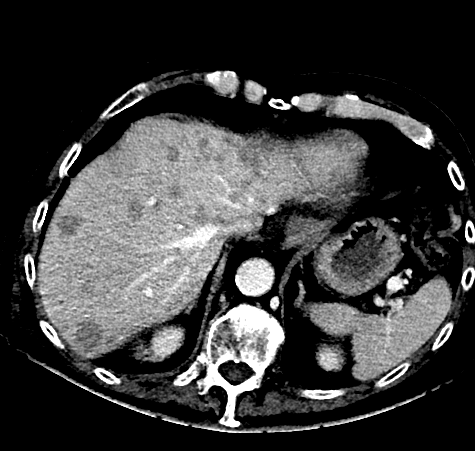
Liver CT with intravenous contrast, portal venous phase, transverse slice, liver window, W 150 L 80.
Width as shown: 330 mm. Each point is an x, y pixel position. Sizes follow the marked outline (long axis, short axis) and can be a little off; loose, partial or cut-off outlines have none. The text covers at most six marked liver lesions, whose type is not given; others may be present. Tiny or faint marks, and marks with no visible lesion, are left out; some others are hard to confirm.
- Findings: This slice shows at least six marked liver lesions. (1) Mildly hypoattenuating lesion in the left lobe, at (250, 155). (2) 23 by 20 mm rounded hypoattenuating focal lesion in the right lobe, toward the back, at (88, 334). (3) Rounded hypoattenuating focal lesion, 18 by 16 mm, in the right lobe, at (68, 224). (4) Ovoid hypoattenuating lesion in the right hepatic lobe, at (135, 208). This slice passes near its upper end. (5) Hypoattenuating lesion, 11 by 10 mm, in the liver, at (173, 153). (6) Hypoattenuating lesion, 8 mm, in the liver, at (175, 191).
- Appearance: Lesion 1 is hypoattenuating to the liver parenchyma by about 15 HU (85 versus 100 HU). Its outline is notched, as when neighboring lesions touch.
- Impression: Multiple liver lesions in both lobes. All are hypoattenuating to the liver.